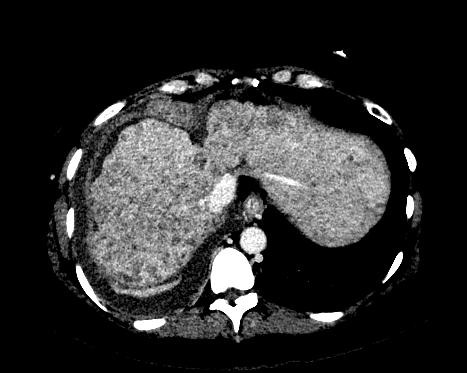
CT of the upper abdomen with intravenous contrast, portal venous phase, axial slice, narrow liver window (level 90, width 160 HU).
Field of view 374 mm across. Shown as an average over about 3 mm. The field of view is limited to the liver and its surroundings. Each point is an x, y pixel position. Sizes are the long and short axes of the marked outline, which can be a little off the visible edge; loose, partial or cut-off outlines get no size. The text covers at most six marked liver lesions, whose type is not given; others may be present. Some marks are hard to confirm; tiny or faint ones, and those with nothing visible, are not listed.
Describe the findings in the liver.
This slice shows a hypoattenuating focal lesion in the left lobe. This slice passes near its upper end.
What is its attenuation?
It is hypoattenuating to the liver parenchyma by about 20 HU (80 versus 100 HU).
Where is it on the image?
It lies at (217, 126).